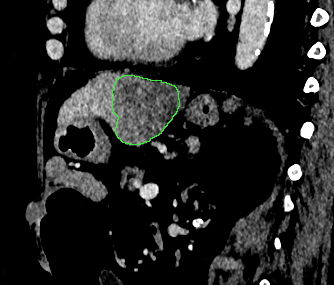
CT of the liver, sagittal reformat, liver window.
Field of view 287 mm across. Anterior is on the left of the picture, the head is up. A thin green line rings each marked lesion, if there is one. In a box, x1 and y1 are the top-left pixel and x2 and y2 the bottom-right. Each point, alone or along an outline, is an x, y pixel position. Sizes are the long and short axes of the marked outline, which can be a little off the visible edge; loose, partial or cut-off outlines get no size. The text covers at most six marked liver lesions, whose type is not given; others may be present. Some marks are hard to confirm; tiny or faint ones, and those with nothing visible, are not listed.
A mass lesion is seen in the left lobe, abutting the liver capsule; it measures about 64 x 57 mm on this plane.